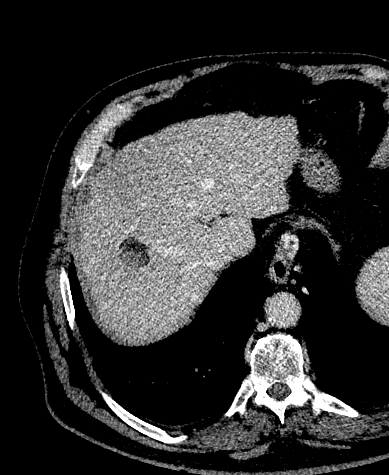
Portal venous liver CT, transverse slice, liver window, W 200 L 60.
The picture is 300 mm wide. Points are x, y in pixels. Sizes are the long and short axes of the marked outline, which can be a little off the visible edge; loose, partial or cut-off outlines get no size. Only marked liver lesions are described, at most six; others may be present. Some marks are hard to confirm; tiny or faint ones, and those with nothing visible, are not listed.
- Findings: There is a hypoattenuating lesion in the right liver lobe, measuring about 25 x 21 mm.
- Appearance: Its attenuation is about 25 HU; the adjacent liver is about 75 HU. It is heterogeneous, ranging from about -20 to 60 HU.
- Impression: Hypoattenuating lesion, 2.5 cm, in the right liver lobe.